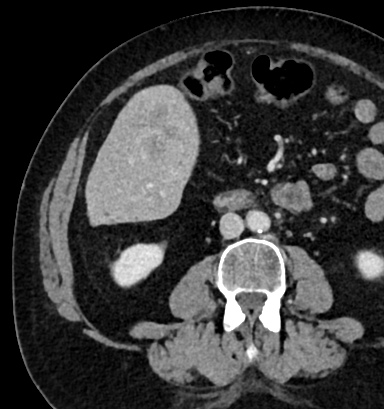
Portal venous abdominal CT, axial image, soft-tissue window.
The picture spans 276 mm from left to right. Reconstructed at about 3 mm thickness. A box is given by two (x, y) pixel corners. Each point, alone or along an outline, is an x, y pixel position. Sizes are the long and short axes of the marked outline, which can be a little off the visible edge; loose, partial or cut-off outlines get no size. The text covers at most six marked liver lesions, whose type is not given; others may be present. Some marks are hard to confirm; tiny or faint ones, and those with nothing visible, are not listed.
- Findings: This slice shows a lobulated hypoattenuating lesion in the liver. This slice passes near its lower end.
- Appearance: It is hypoattenuating to the liver parenchyma by about 20 HU (80 versus 100 HU). Its outline is notched, as when neighboring lesions touch.
- Position: (157, 119).
- Impression: Lobulated hypoattenuating lesion in the liver on this slice.